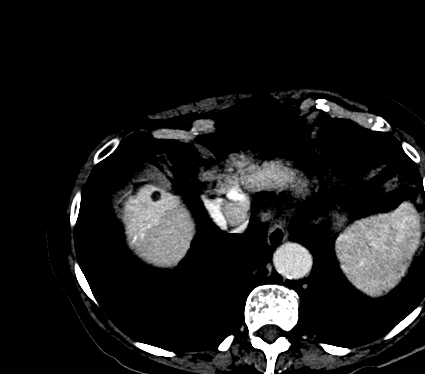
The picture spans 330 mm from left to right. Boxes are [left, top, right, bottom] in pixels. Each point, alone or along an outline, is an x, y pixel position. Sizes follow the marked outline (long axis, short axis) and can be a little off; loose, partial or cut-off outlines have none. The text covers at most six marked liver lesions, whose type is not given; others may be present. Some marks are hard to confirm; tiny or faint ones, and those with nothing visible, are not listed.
Portal venous abdominal CT, transverse slice, liver window.
A hypoattenuating lesion is seen in the right lobe; it measures about 8 mm on this slice. At this size it is too small to characterize. Its edge follows 154,191 158,191 160,194 160,197 157,200 153,200 151,198 151,194.